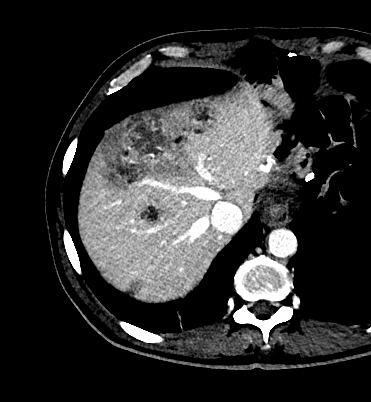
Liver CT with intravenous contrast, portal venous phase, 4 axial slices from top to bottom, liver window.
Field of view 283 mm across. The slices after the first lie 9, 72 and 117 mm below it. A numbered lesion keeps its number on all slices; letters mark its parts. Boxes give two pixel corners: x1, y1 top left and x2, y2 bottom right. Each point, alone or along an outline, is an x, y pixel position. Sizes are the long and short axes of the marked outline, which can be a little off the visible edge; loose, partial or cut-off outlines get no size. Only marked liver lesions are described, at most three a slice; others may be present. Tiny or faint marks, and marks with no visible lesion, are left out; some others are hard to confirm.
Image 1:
This slice shows four marked liver lesions. (1) Large hypoattenuating mass lesion, mainly in the right lobe, at (143, 146). (2) Rounded hypoattenuating focal lesion, 1.6 x 1.4 cm, in the liver, within x1=192 y1=105 x2=210 y2=122. (3) Rounded hypoattenuating, poorly enhancing focal lesion, in the right hepatic lobe, at (150, 213). It is larger on the slices above. Lesion 1 measures about 85 HU against about 115 HU in the liver around it. It shows heterogeneous contrast enhancement, from about 55 to 115 HU.
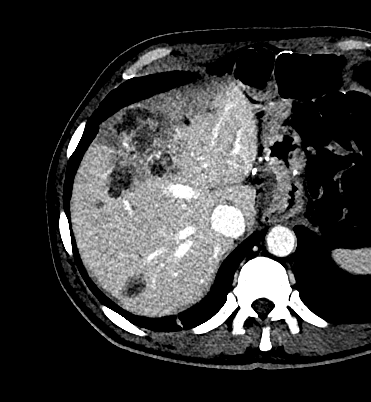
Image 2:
Three marked liver lesions are seen on this slice. (1) 7.6 x 5.7 cm hypoattenuating mass lesion mainly in the right lobe, within x1=105 y1=108 x2=174 y2=197. (4) Hypoattenuating lesion, 1.9 x 1.5 cm, in the right liver lobe, posteriorly, within x1=123 y1=275 x2=145 y2=296. (5) Hypoattenuating lesion, 0.6 cm, in the right hepatic lobe, within x1=96 y1=201 x2=103 y2=207. Lesion 5 is too small to characterize. Lesion 1 is hypoattenuating to the liver parenchyma by about 45 HU (75 versus 120 HU). It shows heterogeneous contrast enhancement, from about 40 to 115 HU.
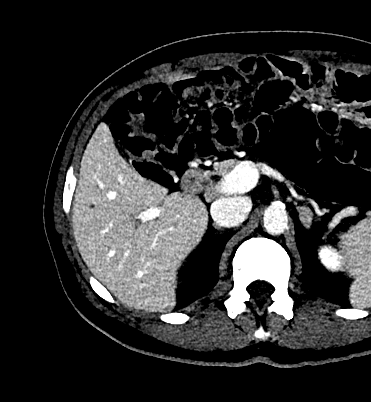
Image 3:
(6) There is a hypoattenuating focal lesion in the right liver lobe, measuring about 0.3 cm. It is too small to characterize. It lies within x1=90 y1=204 x2=93 y2=207.
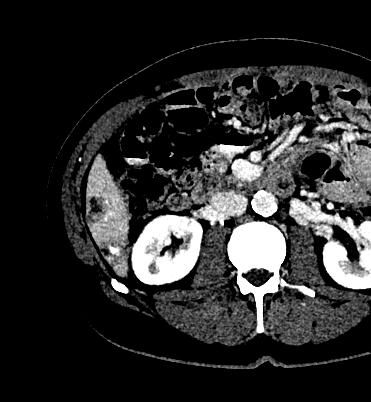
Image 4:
Two focal liver lesions are marked on this slice. (7) 1.6 x 1.3 cm hypoattenuating, poorly enhancing focal lesion in the right liver lobe, within x1=88 y1=197 x2=104 y2=217. (8) Hyperattenuating lesion in the right hepatic lobe, at (113, 249). Lesion 7's attenuation is about 50 HU; the adjacent liver is about 125 HU.
IMPRESSION: These slices show eight marked liver lesions.